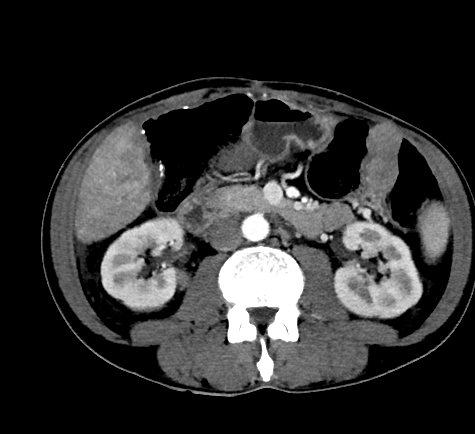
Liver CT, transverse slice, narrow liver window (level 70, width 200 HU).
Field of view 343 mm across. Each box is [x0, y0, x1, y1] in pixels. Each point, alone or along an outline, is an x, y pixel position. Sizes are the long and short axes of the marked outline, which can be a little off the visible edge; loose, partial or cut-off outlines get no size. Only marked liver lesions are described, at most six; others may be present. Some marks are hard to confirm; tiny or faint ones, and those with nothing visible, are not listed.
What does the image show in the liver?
A lesion is seen in the right liver lobe.
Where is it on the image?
Position: (127, 176).